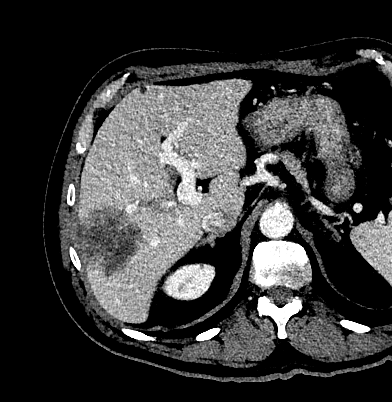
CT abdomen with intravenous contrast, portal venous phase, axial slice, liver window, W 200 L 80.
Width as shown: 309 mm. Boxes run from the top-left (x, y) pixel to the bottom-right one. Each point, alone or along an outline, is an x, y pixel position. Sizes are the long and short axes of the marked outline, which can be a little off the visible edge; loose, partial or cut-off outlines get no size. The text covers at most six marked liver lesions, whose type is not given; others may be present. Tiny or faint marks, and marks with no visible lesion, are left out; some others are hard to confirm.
On this image: This slice shows two marked liver lesions. (1) Round poorly enhancing, hypoattenuating lesion, 55 x 52 mm, in the right lobe, outline 103,206 113,207 121,210 125,214 126,218 129,221 136,224 141,230 141,241 137,250 130,258 126,266 123,269 115,271 109,275 107,275 98,264 86,258 80,252 76,244 76,233 82,222 93,209. (2) 6 mm hypoattenuating lesion in the right liver lobe, anteriorly, within (140, 86) to (145, 92). Lesion 2 is too small to characterize. Lesion 1 is hypoattenuating to the liver parenchyma by about 60 HU (50 versus 110 HU).
Summary: Multiple liver lesions in the right lobe, up to 5.5 cm here.